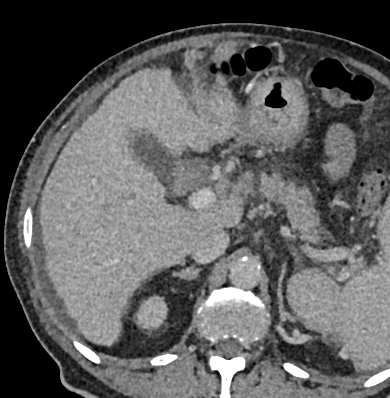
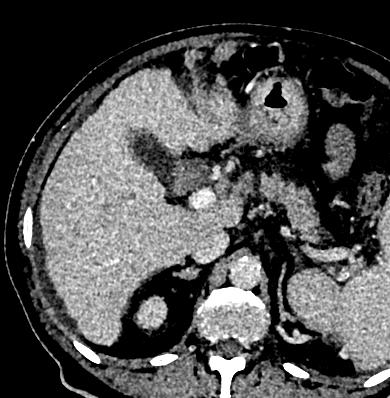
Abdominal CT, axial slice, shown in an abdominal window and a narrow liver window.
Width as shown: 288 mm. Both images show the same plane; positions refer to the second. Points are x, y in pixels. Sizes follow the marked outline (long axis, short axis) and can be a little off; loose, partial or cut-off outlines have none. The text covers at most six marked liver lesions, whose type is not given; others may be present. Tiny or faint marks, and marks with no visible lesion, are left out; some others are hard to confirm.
Faintly hypoattenuating lesion in the left liver lobe. This slice passes near its lower end. It measures about 70 HU against about 80 HU in the liver around it. It lies at (202, 104).